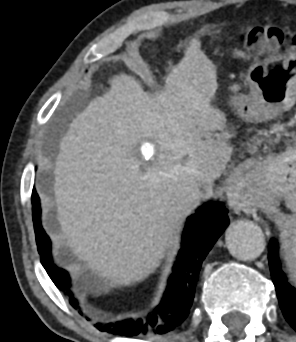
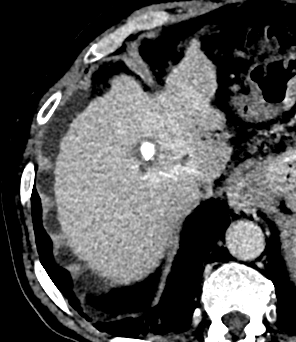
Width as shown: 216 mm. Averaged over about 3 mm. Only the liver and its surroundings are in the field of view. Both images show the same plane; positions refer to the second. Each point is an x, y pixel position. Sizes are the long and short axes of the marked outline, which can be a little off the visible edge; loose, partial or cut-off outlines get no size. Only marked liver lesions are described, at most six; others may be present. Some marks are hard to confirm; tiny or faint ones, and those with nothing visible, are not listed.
Liver CT, axial slice, shown in an abdominal window and a narrow liver window.
Description: Round hyperattenuating lesion in the liver, about 20 x 17 mm. It measures about 175 HU against about 100 HU in the liver around it. A markedly hyperattenuating focus of over 300 HU lies within it.
Conclusion: Round hyperattenuating lesion, 2.0 cm, in the liver.